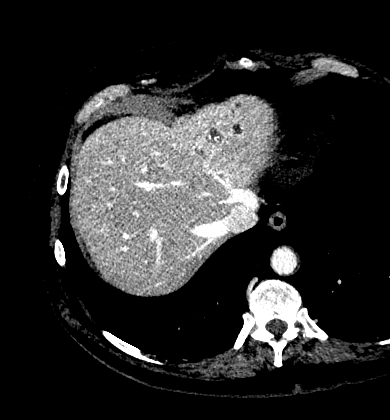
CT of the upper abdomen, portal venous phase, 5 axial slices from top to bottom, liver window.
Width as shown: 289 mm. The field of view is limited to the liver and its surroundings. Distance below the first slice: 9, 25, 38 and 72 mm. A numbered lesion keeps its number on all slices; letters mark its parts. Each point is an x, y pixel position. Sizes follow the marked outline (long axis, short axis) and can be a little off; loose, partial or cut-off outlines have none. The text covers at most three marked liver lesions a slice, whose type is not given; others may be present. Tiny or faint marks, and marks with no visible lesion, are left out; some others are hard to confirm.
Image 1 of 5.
(1) There is an ovoid hypoattenuating lesion in the liver, measuring about 1.0 x 0.8 cm. Its attenuation is about 65 HU; the adjacent liver is about 120 HU. It is well circumscribed. It lies at (216, 136).
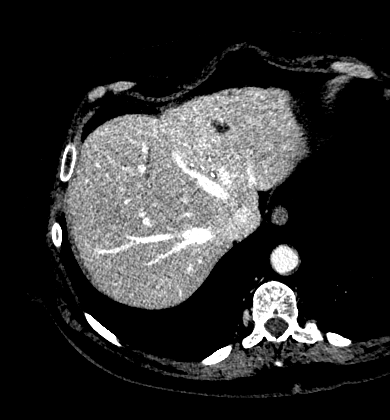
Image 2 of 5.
(2) Hypoattenuating lesion in the liver, about 1.0 x 0.7 cm. It is hypoattenuating to the liver parenchyma by about 95 HU (25 versus 120 HU). It is well circumscribed. It lies at (219, 128).
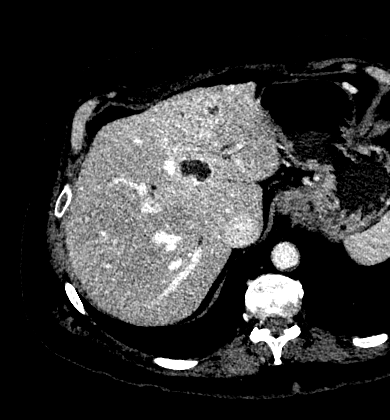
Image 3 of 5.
Two marked liver lesions are seen on this slice. (3) Ovoid hypoattenuating lesion, 2.3 x 1.3 cm, in the liver, at (198, 169). (4) Hypoattenuating lesion, 0.7 cm, in the left liver lobe, at (213, 110). Lesion 4 is too small to characterize. Lesion 3 is hypoattenuating to the liver parenchyma by about 100 HU (25 versus 125 HU). Its margin is well defined.
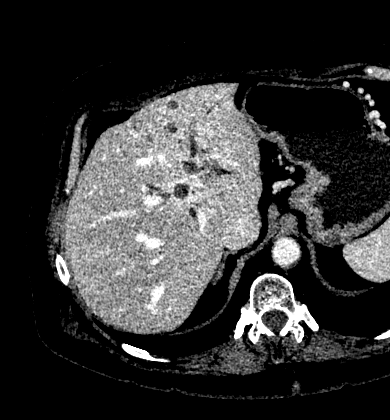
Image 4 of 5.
At least three marked liver lesions are seen on this slice. (5) Hypoattenuating focal lesion, 1.0 x 1.0 cm, in the right lobe, at (180, 190). (6) 0.8 x 0.6 cm hypoattenuating lesion in the liver, at (171, 128). (7) 0.8 x 0.6 cm hypoattenuating lesion in the liver, at (172, 104). At this size, lesions 6 and 7 are too small to characterize. Lesion 5's attenuation is about 40 HU; the adjacent liver is about 130 HU. It is well defined.
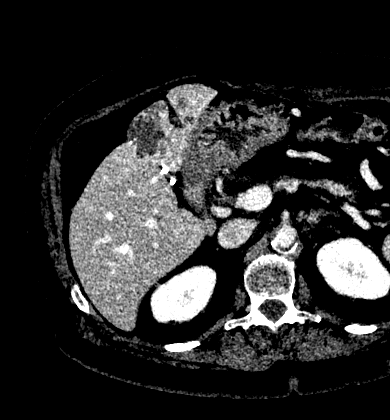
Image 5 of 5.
Two focal liver lesions are marked on this slice. (8) Rounded hypoattenuating, poorly enhancing mass lesion, 3.1 x 2.7 cm, mainly in the right lobe, subcapsular, at (147, 134). (9) Faintly hypoattenuating lesion, in the liver, at (176, 98). Lesion 8's attenuation is about 50 HU; the adjacent liver is about 115 HU.
Summary: These slices show nine marked liver lesions in both lobes. The largest spans 27 mm transverse, 31 mm anteroposterior and 27 mm craniocaudal, volume about 10 mL.